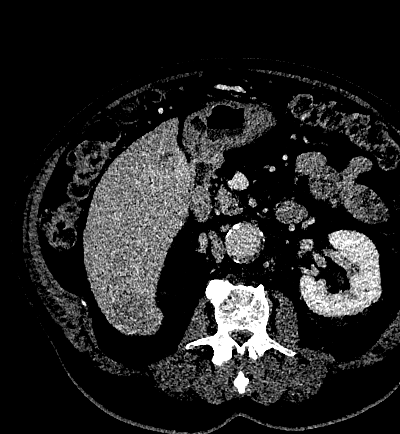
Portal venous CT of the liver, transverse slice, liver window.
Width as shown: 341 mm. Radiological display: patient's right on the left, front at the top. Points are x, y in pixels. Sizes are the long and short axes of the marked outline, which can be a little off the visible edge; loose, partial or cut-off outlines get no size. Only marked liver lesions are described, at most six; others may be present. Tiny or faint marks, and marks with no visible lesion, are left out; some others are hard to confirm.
{"findings": "This slice shows two marked liver lesions. (1) Hypoattenuating lesion, in the right lobe, posteriorly, at (132, 310). It is larger on the slices above. (2) Slightly hypoattenuating focal lesion in the liver, at (167, 161).", "appearance": "Lesion 1's attenuation is about 70 HU; the adjacent liver is about 90 HU.", "impression": "Two liver lesions on this slice."}